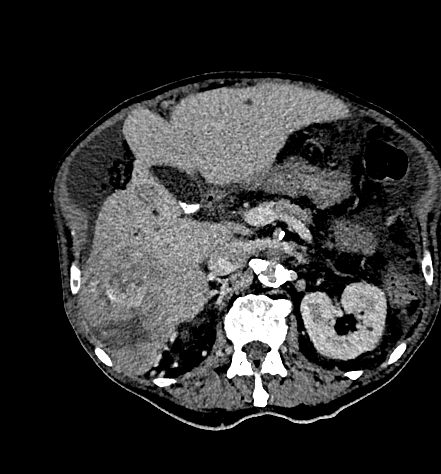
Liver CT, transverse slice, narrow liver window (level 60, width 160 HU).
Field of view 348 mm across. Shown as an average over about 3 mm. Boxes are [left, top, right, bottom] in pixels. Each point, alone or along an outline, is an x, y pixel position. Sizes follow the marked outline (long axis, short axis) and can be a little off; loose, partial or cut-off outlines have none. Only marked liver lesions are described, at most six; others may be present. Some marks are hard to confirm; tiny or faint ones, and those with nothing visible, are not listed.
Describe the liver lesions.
At least two marked liver lesions are seen on this slice. (1) Large heterogeneous lesion in the right liver lobe, at (123, 285). It is larger on the slices above. (2) Hypoattenuating lesion, 0.6 cm, in the left hepatic lobe, within [245, 99, 251, 104]. Lesion 2 is too small to characterize.
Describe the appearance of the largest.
Lesion 1's attenuation is heterogeneous, from about 20 to 80 HU. Its outline is notched, as when neighboring lesions touch.